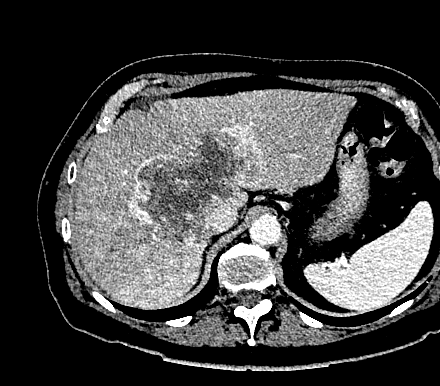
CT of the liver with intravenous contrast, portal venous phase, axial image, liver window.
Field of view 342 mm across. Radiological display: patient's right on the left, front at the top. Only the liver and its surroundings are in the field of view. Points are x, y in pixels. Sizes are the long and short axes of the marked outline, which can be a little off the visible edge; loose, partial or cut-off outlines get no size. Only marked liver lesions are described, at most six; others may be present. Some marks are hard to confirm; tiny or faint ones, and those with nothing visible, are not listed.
A hypoattenuating lesion is seen in the liver; it measures about 104 by 68 mm overall on this slice. Its attenuation is about 50 HU; the adjacent liver is about 85 HU. It enhances only in part, measuring from about 20 to 105 HU. Its outline is notched, as when neighboring lesions touch.